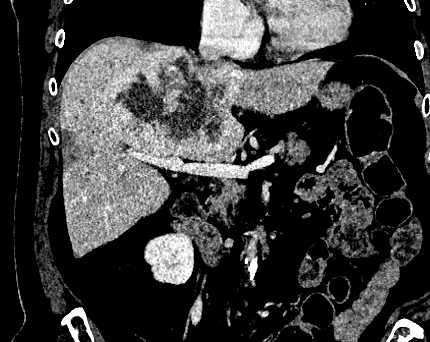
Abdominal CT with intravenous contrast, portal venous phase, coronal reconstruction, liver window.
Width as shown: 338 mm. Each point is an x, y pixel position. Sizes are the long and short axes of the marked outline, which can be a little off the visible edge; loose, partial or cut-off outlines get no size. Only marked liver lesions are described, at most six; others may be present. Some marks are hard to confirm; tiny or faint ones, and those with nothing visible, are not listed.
{"findings": "This plane shows two marked liver lesions. (1) Large hypoattenuating mass lesion, in the liver, at (181, 97). (2) Ovoid hypoattenuating focal lesion, 28 x 16 mm, in the right lobe, at (70, 143).", "appearance": "Lesion 1 measures about 65 HU against about 120 HU in the liver around it. It is partially enhancing, ranging from about 20 to 135 HU. It could be a cluster of lesions or two adjacent lesions that have merged.", "impression": "Multiple liver lesions."}